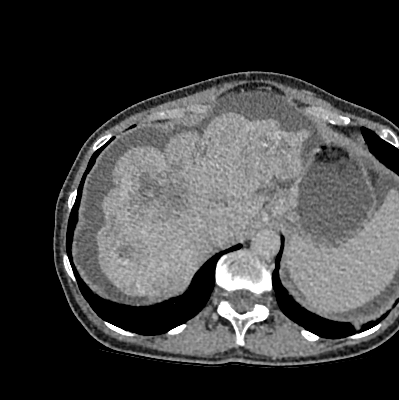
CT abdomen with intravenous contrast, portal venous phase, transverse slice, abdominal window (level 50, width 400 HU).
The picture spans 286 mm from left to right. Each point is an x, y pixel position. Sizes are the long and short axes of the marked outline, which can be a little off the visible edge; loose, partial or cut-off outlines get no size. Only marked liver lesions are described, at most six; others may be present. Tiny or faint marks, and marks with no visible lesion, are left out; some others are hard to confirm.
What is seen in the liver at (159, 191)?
Hypoattenuating lesion mainly in the right lobe. Its attenuation is about 70 HU; the adjacent liver is about 95 HU. It enhances only in part, measuring from about 30 to 105 HU.
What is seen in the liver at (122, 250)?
Poorly enhancing, hypoattenuating focal lesion in the right liver lobe. It is hypoattenuating to the liver parenchyma by about 35 HU (55 versus 90 HU).